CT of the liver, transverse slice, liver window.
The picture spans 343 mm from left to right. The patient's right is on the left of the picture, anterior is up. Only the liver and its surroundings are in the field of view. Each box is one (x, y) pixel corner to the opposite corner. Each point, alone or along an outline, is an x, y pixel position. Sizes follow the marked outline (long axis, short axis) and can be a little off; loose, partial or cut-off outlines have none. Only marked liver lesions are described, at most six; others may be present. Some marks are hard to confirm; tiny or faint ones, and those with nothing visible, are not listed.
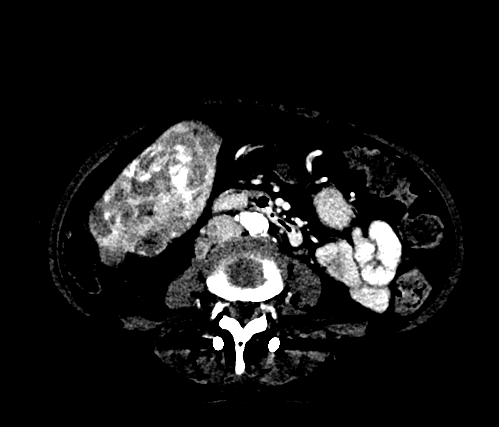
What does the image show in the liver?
This slice shows a large mass lesion mainly in the right lobe. This slice passes near its lower end.
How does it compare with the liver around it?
Its attenuation is heterogeneous.
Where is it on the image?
It lies at (158, 197).